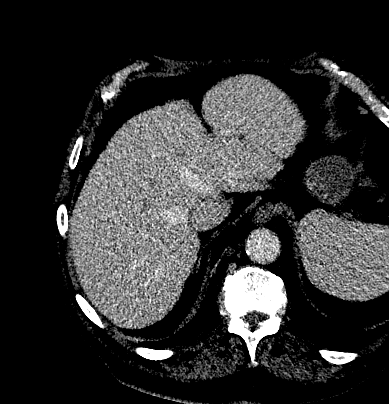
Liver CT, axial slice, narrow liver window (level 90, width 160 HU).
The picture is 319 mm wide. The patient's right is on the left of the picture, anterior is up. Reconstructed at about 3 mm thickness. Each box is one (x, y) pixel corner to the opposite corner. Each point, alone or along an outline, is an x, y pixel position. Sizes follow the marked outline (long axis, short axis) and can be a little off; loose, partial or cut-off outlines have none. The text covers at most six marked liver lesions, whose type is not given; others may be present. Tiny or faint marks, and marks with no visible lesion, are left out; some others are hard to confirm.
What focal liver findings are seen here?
Hypoattenuating lesion in the left liver lobe, about 4 mm. At this size it is too small to characterize.
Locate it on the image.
It lies within (239, 135) to (243, 139).